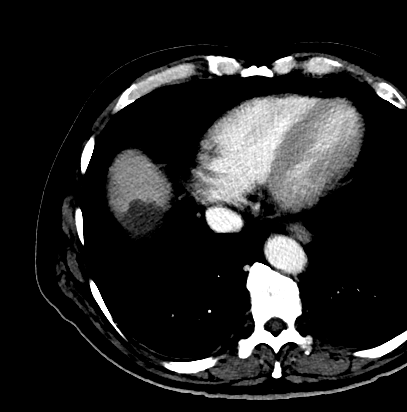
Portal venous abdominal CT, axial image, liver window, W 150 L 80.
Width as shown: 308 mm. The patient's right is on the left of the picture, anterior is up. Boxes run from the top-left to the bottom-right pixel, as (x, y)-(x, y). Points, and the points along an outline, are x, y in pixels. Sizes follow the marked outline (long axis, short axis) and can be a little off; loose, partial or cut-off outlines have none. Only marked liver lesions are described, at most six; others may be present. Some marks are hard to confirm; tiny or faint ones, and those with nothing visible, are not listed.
Description: Hypoattenuating lesion in the right hepatic lobe. This slice passes near its upper end. Its attenuation is about 30 HU; the adjacent liver is about 80 HU. It lies at (143, 217).
Impression: Hypoattenuating lesion in the right hepatic lobe.